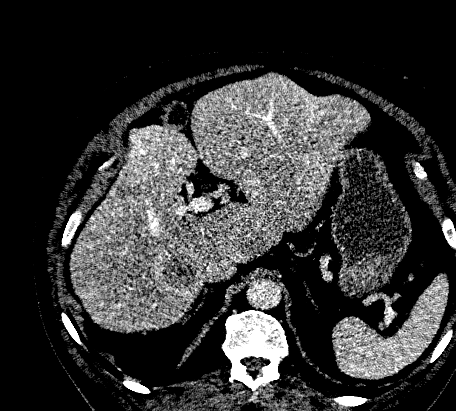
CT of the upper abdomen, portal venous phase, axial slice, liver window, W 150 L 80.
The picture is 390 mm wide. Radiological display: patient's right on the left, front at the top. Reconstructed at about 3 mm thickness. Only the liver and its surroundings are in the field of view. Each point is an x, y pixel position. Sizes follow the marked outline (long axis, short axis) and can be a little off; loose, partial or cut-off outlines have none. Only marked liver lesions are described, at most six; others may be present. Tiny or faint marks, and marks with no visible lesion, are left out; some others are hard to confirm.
{"findings": "This slice shows two marked liver lesions. (1) Rounded hypoattenuating mass, 30 x 29 mm, mainly in the right lobe, at (180, 270). (2) Hypoattenuating lesion, in the right lobe, at (125, 192). It is larger on the slices below.", "appearance": "Lesion 1 measures about 60 HU against about 85 HU in the liver around it.", "impression": "Multiple liver lesions in the right lobe."}